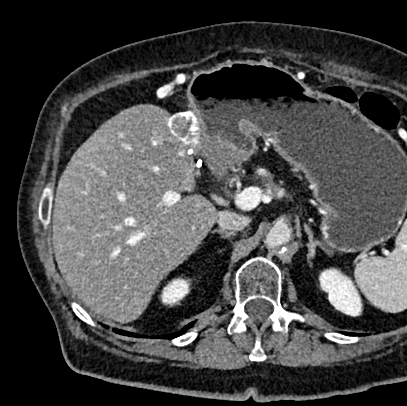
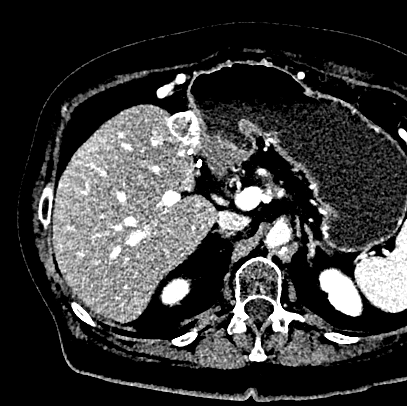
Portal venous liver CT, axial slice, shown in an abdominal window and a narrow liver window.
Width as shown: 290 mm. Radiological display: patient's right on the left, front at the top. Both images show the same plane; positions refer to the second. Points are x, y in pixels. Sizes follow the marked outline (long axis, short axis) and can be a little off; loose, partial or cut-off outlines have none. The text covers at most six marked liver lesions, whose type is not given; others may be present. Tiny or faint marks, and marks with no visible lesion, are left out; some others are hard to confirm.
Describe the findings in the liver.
This slice shows a heterogeneous lesion in the liver, subcapsular.
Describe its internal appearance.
Its attenuation is heterogeneous, from about 40 to 185 HU. A markedly hyperattenuating focus of over 300 HU lies within it.
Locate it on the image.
It lies at (182, 125).